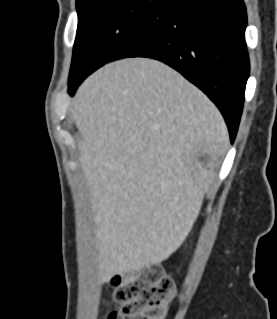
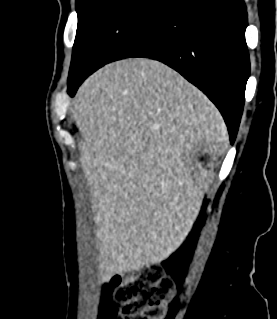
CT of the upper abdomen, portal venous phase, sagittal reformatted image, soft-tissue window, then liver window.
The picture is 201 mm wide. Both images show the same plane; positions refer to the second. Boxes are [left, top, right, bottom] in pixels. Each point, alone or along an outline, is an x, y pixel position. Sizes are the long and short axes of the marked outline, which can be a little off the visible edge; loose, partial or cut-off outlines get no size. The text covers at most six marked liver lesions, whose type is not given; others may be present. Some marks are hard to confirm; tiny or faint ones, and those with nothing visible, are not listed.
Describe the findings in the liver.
A hypoattenuating lesion is seen in the right hepatic lobe, posteriorly.
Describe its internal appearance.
It measures about 75 HU against about 95 HU in the liver around it. It enhances only in part, measuring from about 30 to 95 HU.
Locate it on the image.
It lies at (201, 157).